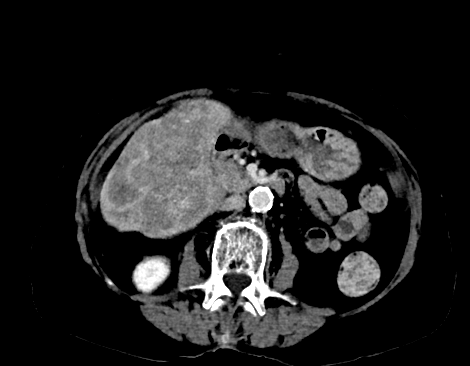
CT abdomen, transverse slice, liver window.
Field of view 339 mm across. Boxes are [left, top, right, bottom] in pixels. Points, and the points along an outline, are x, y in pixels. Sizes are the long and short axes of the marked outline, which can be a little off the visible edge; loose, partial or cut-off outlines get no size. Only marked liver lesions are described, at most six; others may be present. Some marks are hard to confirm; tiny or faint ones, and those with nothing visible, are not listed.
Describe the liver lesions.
A large lesion is seen mainly in the right lobe.
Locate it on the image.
Position: (155, 185).